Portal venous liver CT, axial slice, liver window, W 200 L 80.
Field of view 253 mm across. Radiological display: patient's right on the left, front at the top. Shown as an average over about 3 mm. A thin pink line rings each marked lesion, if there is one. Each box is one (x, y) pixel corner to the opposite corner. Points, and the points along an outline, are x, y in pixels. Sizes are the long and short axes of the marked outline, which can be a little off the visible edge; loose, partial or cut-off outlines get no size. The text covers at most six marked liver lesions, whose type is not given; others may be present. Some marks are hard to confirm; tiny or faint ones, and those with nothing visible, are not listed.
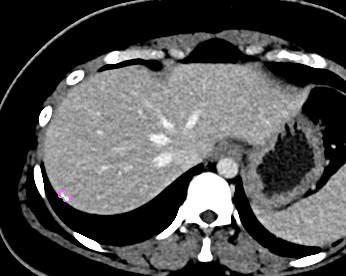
On this image: A hyperattenuating lesion is seen in the right liver lobe, toward the back; it measures about 0.9 x 0.5 cm on this slice. At this size it is too small to characterize.
Summary: Hyperattenuating lesion in the right liver lobe, 9 mm on this slice.